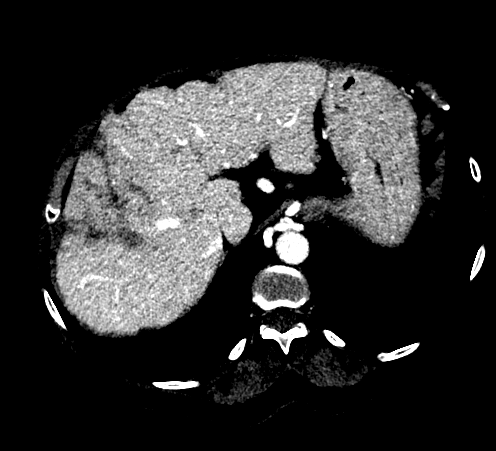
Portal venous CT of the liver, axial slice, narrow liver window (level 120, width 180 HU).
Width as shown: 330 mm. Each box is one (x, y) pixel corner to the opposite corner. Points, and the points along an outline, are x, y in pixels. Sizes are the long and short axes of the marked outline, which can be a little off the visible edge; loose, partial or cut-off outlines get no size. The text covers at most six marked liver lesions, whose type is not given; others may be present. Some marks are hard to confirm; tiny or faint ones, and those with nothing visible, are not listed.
Findings: This slice shows two marked areas that join into one lesion outside it. (1a) Lobulated hypoattenuating part in the right liver lobe, at (78, 228). This slice passes near its lower end. (1b) Hypoattenuating part in the right lobe, at (132, 239). It is larger on the slices above. Part 1a is hypoattenuating to the liver parenchyma by about 55 HU (80 versus 135 HU). It may consist of adjoining lesions.